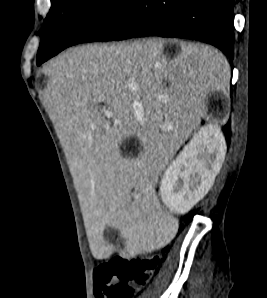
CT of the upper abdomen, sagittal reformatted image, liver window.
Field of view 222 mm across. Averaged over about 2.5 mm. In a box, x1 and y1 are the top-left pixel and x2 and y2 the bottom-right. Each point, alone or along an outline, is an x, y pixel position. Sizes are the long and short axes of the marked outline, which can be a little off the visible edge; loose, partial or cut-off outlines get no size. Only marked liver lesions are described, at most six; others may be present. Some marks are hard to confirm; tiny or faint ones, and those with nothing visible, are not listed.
FINDINGS: This plane shows at least five marked liver lesions. (1) Hypoattenuating lesion, 2.5 x 2.0 cm, in the right hepatic lobe, toward the back, within x1=205 y1=90 x2=228 y2=118. (2) Hypoattenuating focal lesion, 2.1 x 1.9 cm, in the right hepatic lobe, within x1=119 y1=136 x2=143 y2=158. (3) 2.4 x 1.5 cm hypoattenuating lesion in the right hepatic lobe, within x1=103 y1=226 x2=125 y2=251. (4) Round hypoattenuating focal lesion, 1.6 x 1.4 cm, in the right hepatic lobe, within x1=162 y1=42 x2=180 y2=58. (5) 1.4 x 1.2 cm hypoattenuating focal lesion in the liver, within x1=35 y1=73 x2=48 y2=89. Lesion 1 measures about 45 HU against about 95 HU in the liver around it.
Impression: Multiple liver lesions, up to 2.5 cm here. All are hypoattenuating to the liver.